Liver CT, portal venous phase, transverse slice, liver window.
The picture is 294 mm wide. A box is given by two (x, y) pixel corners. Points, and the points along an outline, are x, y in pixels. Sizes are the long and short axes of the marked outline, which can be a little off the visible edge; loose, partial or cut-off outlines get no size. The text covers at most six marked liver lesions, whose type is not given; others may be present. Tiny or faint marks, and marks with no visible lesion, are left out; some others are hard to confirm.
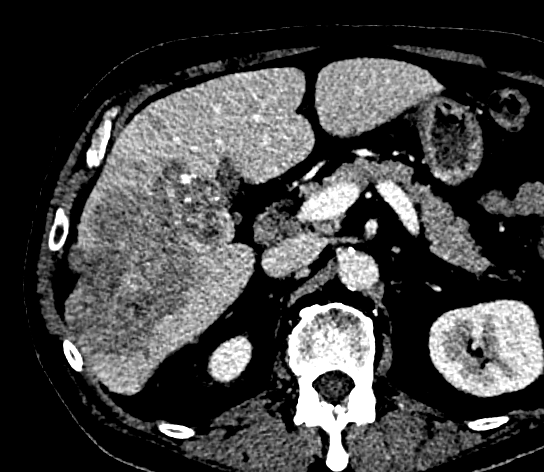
{"findings": "This slice shows two marked areas that join into one lesion outside it. (1a) 118 by 70 mm hypoattenuating part in the right lobe, within (67, 161)-(229, 358). (1b) 5 mm hypoattenuating part in the right hepatic lobe, anteriorly, within (153, 121)-(160, 128).", "appearance": "Part 1a's attenuation is about 70 HU; the adjacent liver is about 100 HU. It enhances unevenly, from about 45 to 100 HU."}